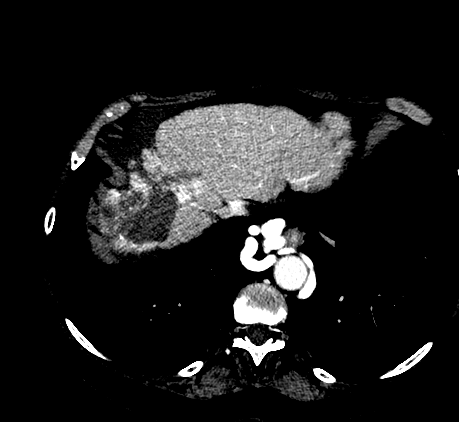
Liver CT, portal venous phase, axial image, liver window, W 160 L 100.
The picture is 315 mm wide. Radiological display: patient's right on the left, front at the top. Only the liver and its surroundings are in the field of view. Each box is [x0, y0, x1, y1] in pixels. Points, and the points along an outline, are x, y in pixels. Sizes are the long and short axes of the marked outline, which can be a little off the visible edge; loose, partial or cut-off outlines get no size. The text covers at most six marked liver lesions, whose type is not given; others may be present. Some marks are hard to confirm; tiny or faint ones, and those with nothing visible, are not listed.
This slice shows a poorly enhancing, hypoattenuating lesion in the right lobe. It measures about 55 HU against about 110 HU in the liver around it. Position: (141, 220).